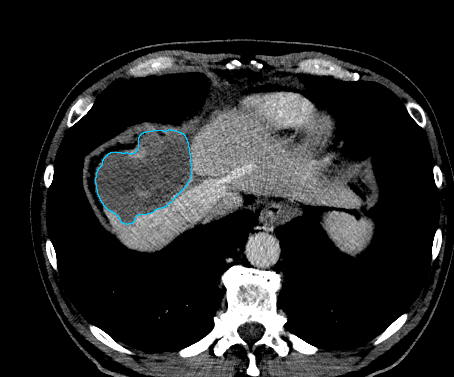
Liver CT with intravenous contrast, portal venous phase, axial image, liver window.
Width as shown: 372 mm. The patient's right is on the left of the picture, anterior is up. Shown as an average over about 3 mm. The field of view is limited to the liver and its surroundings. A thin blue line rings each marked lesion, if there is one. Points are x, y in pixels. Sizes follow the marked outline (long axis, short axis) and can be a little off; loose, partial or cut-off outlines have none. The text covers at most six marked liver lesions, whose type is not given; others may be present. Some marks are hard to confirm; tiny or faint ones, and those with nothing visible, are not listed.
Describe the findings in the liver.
There is a hypoattenuating, poorly enhancing mass mainly in the right lobe, measuring about 87 x 64 mm.
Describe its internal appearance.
Its attenuation is about 55 HU; the adjacent liver is about 110 HU.